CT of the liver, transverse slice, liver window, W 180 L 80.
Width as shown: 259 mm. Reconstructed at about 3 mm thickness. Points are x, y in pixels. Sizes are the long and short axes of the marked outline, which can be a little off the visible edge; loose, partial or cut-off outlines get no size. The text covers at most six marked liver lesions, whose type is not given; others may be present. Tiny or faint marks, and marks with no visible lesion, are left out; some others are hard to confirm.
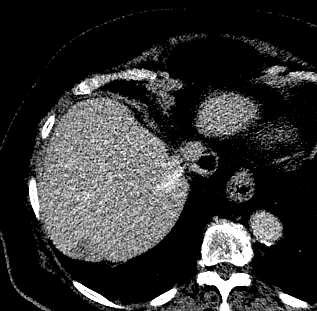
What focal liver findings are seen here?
There is a round hypoattenuating focal lesion in the right lobe, toward the back, abutting the liver capsule, measuring about 20 x 18 mm.
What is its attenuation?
Its attenuation is about 70 HU; the adjacent liver is about 95 HU.